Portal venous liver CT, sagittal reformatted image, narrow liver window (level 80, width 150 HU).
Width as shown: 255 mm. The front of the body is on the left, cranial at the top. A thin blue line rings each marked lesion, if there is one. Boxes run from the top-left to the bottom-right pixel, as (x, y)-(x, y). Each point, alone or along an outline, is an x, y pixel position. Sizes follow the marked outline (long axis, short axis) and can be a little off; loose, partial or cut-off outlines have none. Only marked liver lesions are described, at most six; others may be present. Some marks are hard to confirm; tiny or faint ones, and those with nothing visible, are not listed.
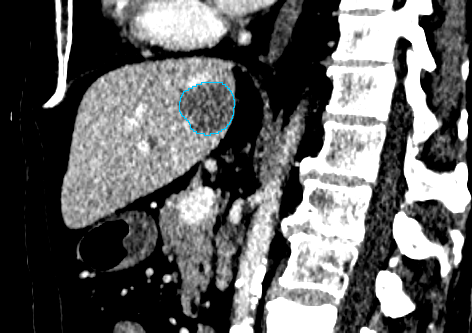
FINDINGS: A rounded hypoattenuating, poorly enhancing lesion is seen mainly in the left lobe, subcapsular; it measures about 3.0 x 2.9 cm on this plane. It measures about 60 HU against about 100 HU in the liver around it.
Impression: Rounded hypoattenuating, poorly enhancing lesion, 3.0 cm, mainly in the left lobe.